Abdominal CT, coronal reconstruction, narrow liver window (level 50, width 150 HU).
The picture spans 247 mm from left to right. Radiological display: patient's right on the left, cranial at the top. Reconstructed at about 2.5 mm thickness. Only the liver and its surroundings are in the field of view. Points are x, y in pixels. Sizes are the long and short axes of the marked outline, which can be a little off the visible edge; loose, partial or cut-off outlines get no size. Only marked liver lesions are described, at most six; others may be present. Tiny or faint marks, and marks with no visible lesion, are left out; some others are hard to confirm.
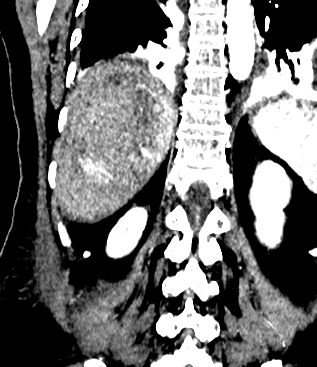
- Findings: Large lobulated heterogeneous lesion in the right liver lobe.
- Appearance: It could be a cluster of lesions or two adjacent lesions that have merged.
- Position: (115, 124).
- Impression: Large lobulated heterogeneous lesion in the right liver lobe.